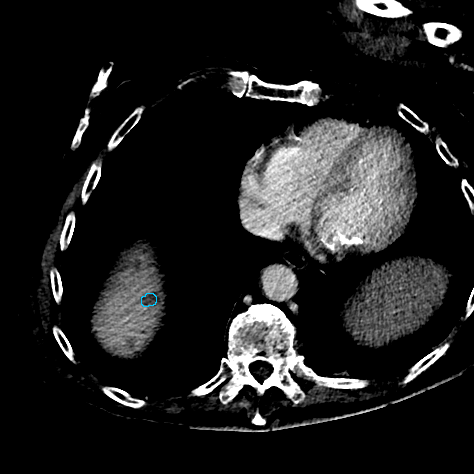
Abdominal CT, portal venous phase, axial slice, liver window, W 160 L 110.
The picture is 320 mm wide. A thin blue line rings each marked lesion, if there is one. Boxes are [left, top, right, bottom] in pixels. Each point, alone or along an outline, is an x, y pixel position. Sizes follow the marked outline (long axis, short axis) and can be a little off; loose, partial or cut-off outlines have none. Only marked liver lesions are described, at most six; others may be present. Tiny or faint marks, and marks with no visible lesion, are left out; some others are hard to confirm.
FINDINGS: A hypoattenuating lesion is seen in the right hepatic lobe; it measures about 10 by 8 mm on this slice. It measures about 70 HU against about 100 HU in the liver around it.
Summary: Hypoattenuating lesion in the right hepatic lobe, up to 1.0 cm here.